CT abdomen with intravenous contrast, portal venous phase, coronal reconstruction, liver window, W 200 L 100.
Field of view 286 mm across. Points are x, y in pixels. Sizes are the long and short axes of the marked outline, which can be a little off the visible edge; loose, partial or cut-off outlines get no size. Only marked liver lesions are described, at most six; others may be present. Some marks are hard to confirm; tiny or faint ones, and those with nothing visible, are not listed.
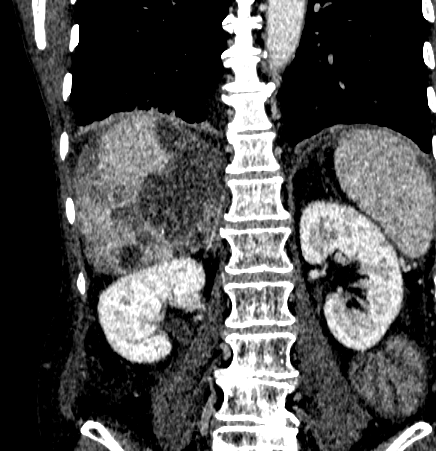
On this image: This plane shows a hypoattenuating lesion mainly in the right lobe, about 10.6 x 6.8 cm overall. It measures about 55 HU against about 115 HU in the liver around it. It enhances only in part, measuring from about 25 to 90 HU. It may consist of adjoining lesions.
Summary: Hypoattenuating lesion mainly in the right lobe, up to 10.6 cm here.